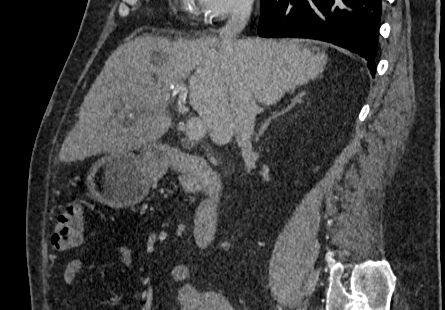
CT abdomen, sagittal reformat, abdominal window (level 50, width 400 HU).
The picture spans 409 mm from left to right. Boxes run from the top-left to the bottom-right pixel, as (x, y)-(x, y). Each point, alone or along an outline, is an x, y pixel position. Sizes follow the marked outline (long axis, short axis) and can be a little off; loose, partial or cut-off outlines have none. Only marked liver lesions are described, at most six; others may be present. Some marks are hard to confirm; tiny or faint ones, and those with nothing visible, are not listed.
This plane shows at least two marked liver lesions. (1) Lesion, 18 x 17 mm, in the liver, within (150, 49)-(168, 67). (2) Lesion, in the left hepatic lobe, at (124, 118).